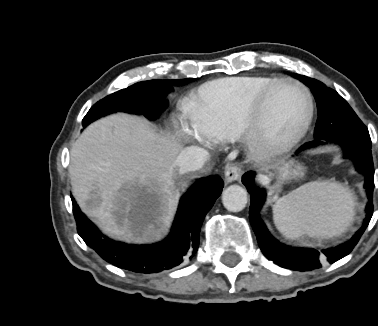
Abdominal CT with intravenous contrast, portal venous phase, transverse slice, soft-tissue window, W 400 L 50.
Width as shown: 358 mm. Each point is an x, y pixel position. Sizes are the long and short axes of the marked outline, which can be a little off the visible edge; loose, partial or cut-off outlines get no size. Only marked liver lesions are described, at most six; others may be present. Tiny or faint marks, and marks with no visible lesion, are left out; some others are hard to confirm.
Description: This slice shows at least two marked areas that join into one lesion outside it. (1a) Round poorly enhancing, hypoattenuating part, 60 x 58 mm, in the right hepatic lobe, toward the back, at (139, 207). (1b) 27 x 17 mm hypoattenuating part in the right lobe, at (93, 201). Part 1a's attenuation is about 45 HU; the adjacent liver is about 100 HU.